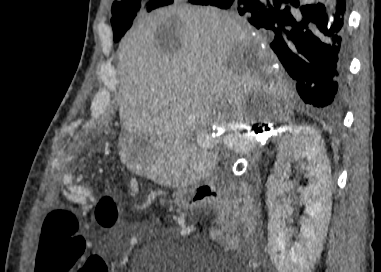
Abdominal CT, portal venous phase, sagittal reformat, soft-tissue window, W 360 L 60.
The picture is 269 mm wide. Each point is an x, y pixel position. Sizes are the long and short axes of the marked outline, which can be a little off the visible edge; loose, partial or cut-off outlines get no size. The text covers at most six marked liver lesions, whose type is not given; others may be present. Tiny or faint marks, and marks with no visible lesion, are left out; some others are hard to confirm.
There are three marked areas on this plane; they are parts of two liver lesions. (1a) Poorly enhancing, hypoattenuating part, 6.2 x 3.9 cm overall, in the right hepatic lobe, at (244, 59). (1b) 3.0 x 2.2 cm ovoid poorly enhancing, hypoattenuating part in the liver, at (168, 35). (2) Rounded hypoattenuating, poorly enhancing focal lesion, 2.4 x 2.2 cm, in the liver, at (140, 150). Part 1a is hypoattenuating to the liver parenchyma by about 35 HU (45 versus 80 HU). It could be a cluster of lesions or two adjacent lesions that have merged.